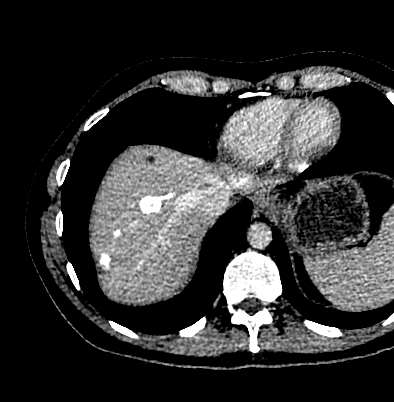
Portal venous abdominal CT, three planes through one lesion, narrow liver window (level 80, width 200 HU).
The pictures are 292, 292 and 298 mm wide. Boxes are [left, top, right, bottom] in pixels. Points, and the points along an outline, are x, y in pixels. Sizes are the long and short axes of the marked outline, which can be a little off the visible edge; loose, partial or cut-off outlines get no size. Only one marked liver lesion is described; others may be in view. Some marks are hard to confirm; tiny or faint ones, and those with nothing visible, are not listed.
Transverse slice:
A rounded markedly hyperattenuating lesion is seen in the right hepatic lobe; it measures about 1.6 x 1.4 cm on this slice. A markedly hyperattenuating focus of over 500 HU lies within it at (144, 203). Outline: 148,195 156,196 160,200 160,205 158,209 154,212 145,212 140,207 141,199 144,196.
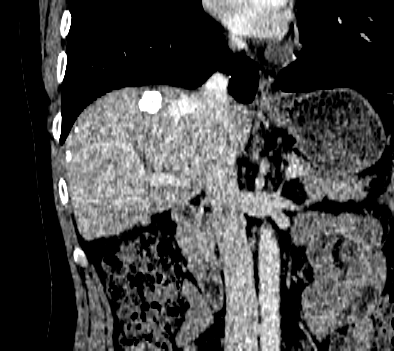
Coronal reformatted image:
1.8 x 1.6 cm. Outline: 146,89 154,89 154,91 158,92 159,94 159,107 158,110 156,110 155,112 145,112 140,107 140,97 141,94 146,91.
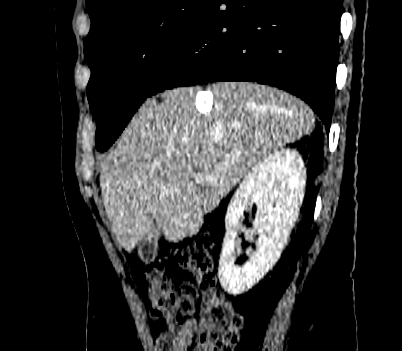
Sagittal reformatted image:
1.8 x 1.3 cm. Its edge follows 200,89 206,89 206,91 210,92 211,94 212,107 211,110 209,110 208,112 199,112 198,110 196,110 195,97 196,92 199,92.
Impression: The lesion has a longest axial diameter of 16 mm over all slices, spans 18 mm from top to bottom and holds about 2.2 mL.